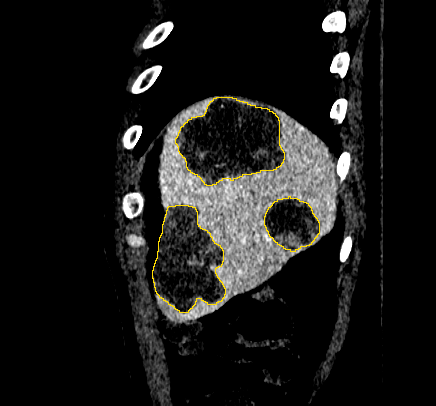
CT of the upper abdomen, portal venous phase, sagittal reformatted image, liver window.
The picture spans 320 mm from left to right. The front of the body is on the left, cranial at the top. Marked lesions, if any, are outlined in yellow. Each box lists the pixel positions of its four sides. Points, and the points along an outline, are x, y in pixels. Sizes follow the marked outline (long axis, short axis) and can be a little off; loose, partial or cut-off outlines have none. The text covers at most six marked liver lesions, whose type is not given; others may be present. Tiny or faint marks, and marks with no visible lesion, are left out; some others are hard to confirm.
Findings: There are three marked areas on this plane; they are parts of two liver lesions. (1a) Hypoattenuating part, 80 x 65 mm, in the right hepatic lobe, at (233, 138). (1b) Poorly enhancing, hypoattenuating part, 78 x 55 mm, in the right liver lobe, abutting the liver capsule, at (185, 269). (2) Round hypoattenuating mass, 41 x 37 mm, in the right hepatic lobe, posteriorly, at (291, 223). Part 1a's attenuation is about 30 HU; the adjacent liver is about 120 HU. Its margin is well defined.
IMPRESSION: Multiple liver lesions in the right lobe, up to 8.0 cm here. All are hypoattenuating to the liver.